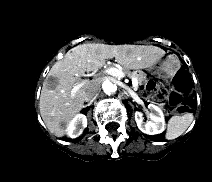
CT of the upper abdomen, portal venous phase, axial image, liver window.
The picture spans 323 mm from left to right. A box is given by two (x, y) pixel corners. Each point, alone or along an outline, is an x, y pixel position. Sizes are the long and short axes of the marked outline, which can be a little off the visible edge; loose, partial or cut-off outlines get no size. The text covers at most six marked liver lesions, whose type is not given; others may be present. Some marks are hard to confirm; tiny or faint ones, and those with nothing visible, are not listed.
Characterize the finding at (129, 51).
Faintly hypoattenuating focal lesion in the left hepatic lobe. This slice passes near its lower end. It measures about 100 HU against about 115 HU in the liver around it.
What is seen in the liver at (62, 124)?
Rounded hypoattenuating focal lesion in the right hepatic lobe, toward the back, about 12 x 11 mm. Its attenuation is about 80 HU; the adjacent liver is about 110 HU.
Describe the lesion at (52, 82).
Rounded hypoattenuating focal lesion in the right lobe, about 23 x 21 mm. It is hypoattenuating to the liver parenchyma by about 30 HU (85 versus 115 HU).